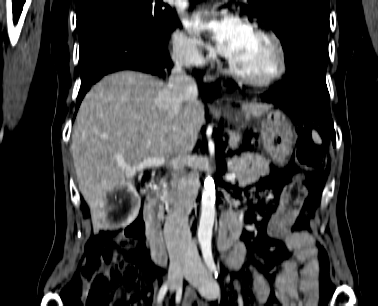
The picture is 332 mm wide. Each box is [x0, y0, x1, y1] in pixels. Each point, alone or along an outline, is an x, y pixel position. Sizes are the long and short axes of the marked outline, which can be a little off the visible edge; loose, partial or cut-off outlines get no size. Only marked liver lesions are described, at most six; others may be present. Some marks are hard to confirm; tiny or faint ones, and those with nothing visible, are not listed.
Abdominal CT, portal venous phase, coronal reconstruction, liver window.
On this image: A hypoattenuating mass lesion is seen in the right lobe, abutting the liver capsule. It is hypoattenuating to the liver parenchyma by about 50 HU (60 versus 110 HU). It is partially enhancing, ranging from about 25 to 120 HU. It lies at (119, 208).
Summary: Hypoattenuating mass lesion in the right lobe.